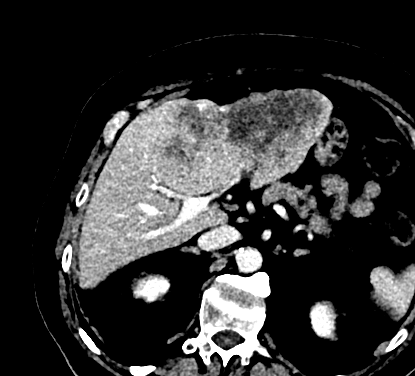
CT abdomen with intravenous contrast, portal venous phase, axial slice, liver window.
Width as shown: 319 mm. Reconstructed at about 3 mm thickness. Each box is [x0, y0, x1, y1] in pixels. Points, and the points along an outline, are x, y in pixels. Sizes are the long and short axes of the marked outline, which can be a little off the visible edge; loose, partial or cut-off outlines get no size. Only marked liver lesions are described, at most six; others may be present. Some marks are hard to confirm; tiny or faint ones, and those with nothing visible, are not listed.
- Findings: Large hypoattenuating mass in the left lobe, abutting the liver capsule.
- Appearance: It measures about 55 HU against about 95 HU in the liver around it. It is partially enhancing, ranging from about 25 to 90 HU. It may consist of adjoining lesions.
- Position: It lies at (269, 129).
- Impression: Large hypoattenuating mass in the left lobe on this slice.